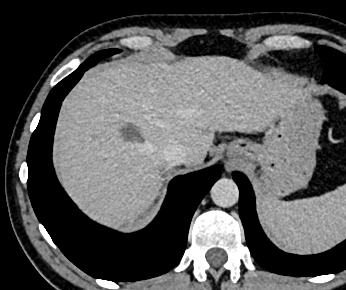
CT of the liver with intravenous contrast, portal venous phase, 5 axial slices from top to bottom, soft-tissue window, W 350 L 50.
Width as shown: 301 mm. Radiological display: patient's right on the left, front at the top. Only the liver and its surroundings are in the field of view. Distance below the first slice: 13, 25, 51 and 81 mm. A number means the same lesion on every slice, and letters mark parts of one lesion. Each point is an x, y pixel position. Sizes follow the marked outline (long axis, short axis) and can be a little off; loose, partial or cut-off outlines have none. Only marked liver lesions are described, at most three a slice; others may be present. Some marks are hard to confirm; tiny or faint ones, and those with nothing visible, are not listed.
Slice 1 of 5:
Two focal liver lesions are marked on this slice. (1) 22 x 15 mm hypoattenuating lesion mainly in the right lobe, at (129, 132). (2) Hypoattenuating lesion, in the right hepatic lobe, at (163, 172). Lesion 1 measures about 25 HU against about 105 HU in the liver around it. It is well circumscribed.
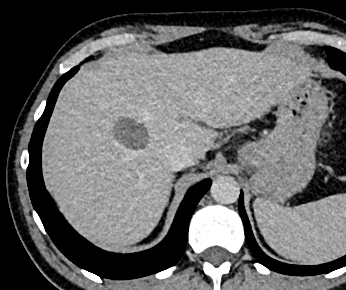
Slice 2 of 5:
(1) Oval hypoattenuating mass mostly in the right hepatic lobe, about 33 x 25 mm. It measures about 35 HU against about 105 HU in the liver around it. Its margin is well defined.
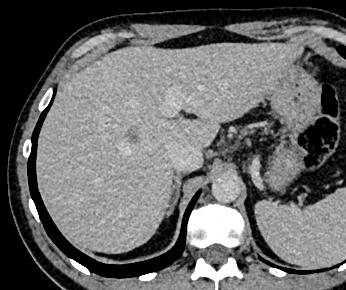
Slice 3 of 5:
(1) There is a hypoattenuating, poorly enhancing lesion in the right hepatic lobe. This slice passes near its lower end. Its attenuation is about 45 HU; the adjacent liver is about 105 HU. Position: (133, 137).
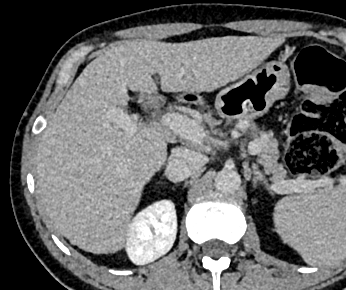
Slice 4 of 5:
No liver lesion is outlined on this slice. Liver attenuation is about 95 HU.
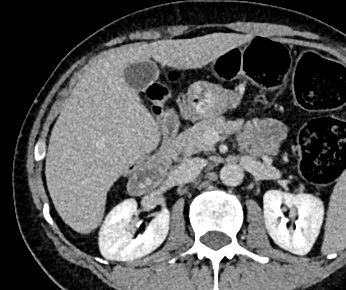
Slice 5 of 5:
No focal liver lesion is marked on this slice. The liver measures about 95 HU.
Summary: Two liver lesions are marked in the scan in the right lobe.